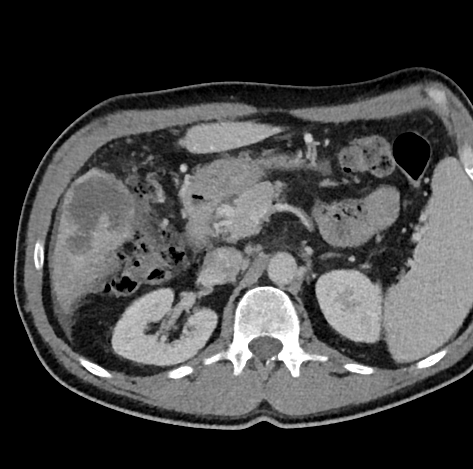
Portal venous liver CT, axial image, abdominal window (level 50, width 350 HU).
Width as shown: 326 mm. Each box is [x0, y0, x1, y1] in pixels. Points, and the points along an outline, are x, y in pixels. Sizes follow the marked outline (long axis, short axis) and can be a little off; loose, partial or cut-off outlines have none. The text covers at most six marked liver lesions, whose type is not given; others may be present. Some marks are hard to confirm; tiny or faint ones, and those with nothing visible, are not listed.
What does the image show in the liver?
There is a hypoattenuating lesion in the right hepatic lobe. It is larger on the slices above.
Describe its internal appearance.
It measures about 30 HU against about 75 HU in the liver around it.
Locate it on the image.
Position: (95, 204).